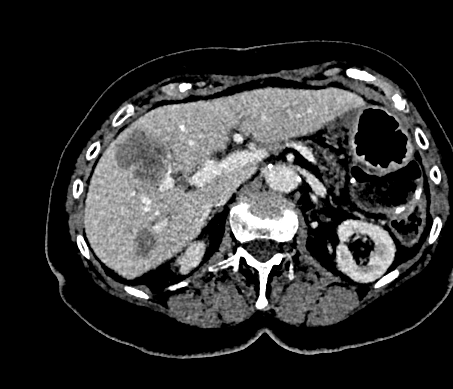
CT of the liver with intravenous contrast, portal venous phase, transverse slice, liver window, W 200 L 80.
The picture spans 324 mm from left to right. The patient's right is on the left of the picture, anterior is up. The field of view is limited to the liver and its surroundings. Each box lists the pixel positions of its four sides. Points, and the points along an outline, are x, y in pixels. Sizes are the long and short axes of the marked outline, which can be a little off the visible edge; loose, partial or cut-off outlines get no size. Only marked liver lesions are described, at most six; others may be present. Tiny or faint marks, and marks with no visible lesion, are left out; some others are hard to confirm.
Findings: Two marked liver lesions are seen on this slice. (1) Rounded hypoattenuating lesion, 45 by 38 mm, in the right lobe, within left=114, top=129, right=168, bottom=189. (2) 20 by 16 mm hypoattenuating lesion in the right lobe, within left=134, top=229, right=156, bottom=256. Lesion 1 is hypoattenuating to the liver parenchyma by about 40 HU (65 versus 105 HU).
Summary: Two liver lesions in the right lobe, the largest 4.5 cm on this slice.